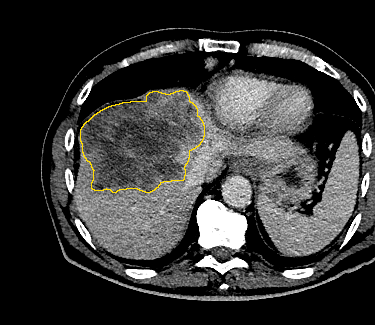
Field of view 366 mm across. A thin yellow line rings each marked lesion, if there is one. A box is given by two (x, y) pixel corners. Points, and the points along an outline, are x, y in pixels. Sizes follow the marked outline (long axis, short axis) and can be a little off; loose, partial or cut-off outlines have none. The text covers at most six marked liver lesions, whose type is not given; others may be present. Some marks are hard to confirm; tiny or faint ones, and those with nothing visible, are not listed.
Abdominal CT, portal venous phase, transverse slice, liver window.
On this image: There is a hypoattenuating, poorly enhancing mass lesion mainly in the right lobe, measuring about 13.0 x 10.1 cm. It is hypoattenuating to the liver parenchyma by about 40 HU (45 versus 85 HU).
IMPRESSION: Hypoattenuating, poorly enhancing mass lesion mainly in the right lobe, up to 13.0 cm here.